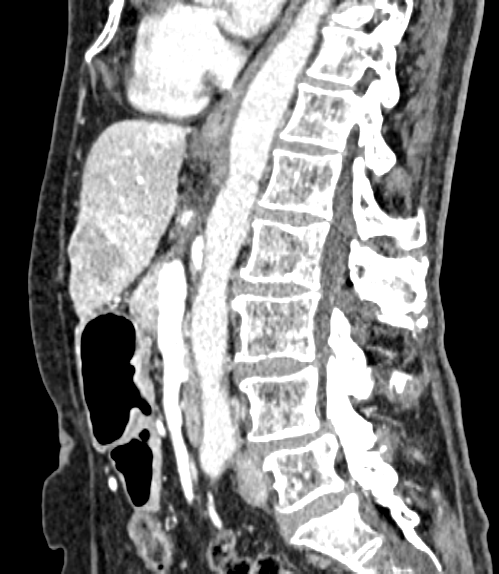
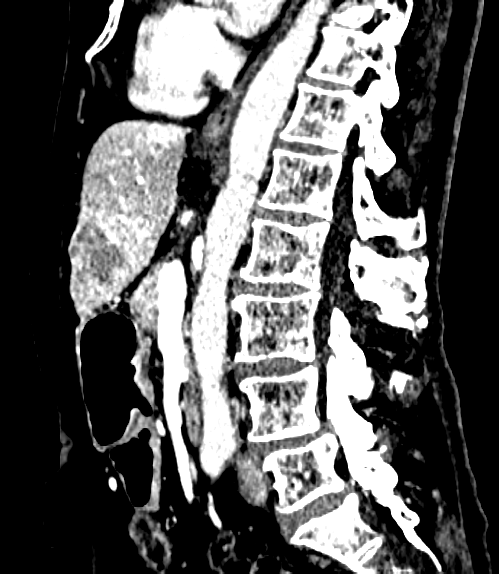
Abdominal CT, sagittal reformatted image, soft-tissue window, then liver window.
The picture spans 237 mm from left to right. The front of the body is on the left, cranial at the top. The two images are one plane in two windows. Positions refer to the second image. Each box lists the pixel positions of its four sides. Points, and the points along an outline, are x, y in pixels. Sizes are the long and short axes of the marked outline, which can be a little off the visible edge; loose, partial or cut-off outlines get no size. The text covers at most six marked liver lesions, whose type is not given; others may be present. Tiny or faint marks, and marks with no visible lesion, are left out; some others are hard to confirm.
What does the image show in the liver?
At least two marked liver lesions are seen on this plane. (1) Hypoattenuating lesion, 3.0 x 2.2 cm, in the left liver lobe, within left=73, top=223, right=122, bottom=283. (2) Hyperattenuating lesion, in the liver, at (162, 131).
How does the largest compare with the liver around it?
Lesion 1 is hypoattenuating to the liver parenchyma by about 55 HU (130 versus 185 HU). Its attenuation is heterogeneous, from about 100 to 175 HU.